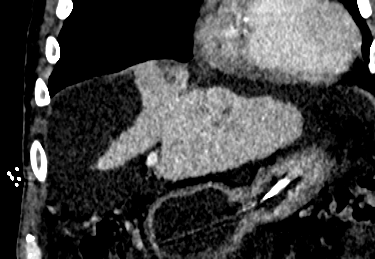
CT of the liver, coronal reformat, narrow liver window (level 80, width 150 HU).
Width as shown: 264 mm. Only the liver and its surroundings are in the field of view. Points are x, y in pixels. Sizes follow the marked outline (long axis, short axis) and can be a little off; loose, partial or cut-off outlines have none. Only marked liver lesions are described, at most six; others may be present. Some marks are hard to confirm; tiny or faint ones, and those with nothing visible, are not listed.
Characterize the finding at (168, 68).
Hypoattenuating lesion in the left hepatic lobe, abutting the liver capsule. This plane passes near its edge. It is hypoattenuating to the liver parenchyma by about 35 HU (60 versus 95 HU).
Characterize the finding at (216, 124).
Hypoattenuating focal lesion in the left hepatic lobe, about 0.4 cm. At this size it is too small to characterize.
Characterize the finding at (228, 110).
Hypoattenuating focal lesion in the left lobe, about 0.8 x 0.6 cm. At this size it is too small to characterize.